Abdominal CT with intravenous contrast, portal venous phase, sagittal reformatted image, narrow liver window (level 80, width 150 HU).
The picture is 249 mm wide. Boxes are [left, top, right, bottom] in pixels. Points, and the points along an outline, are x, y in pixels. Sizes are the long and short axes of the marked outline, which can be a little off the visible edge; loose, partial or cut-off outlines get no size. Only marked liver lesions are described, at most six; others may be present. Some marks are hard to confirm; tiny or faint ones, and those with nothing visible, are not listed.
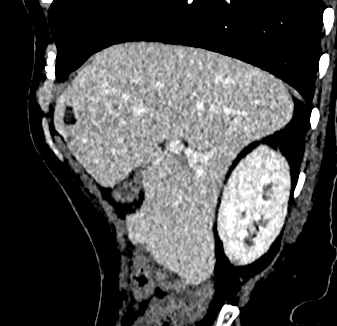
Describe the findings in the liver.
This plane shows an oval hypoattenuating lesion in the liver, about 15 by 10 mm.
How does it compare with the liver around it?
It measures about 20 HU against about 100 HU in the liver around it. It is well circumscribed.
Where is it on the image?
Its edge follows 66,106 72,107 75,118 74,124 65,124 63,120.